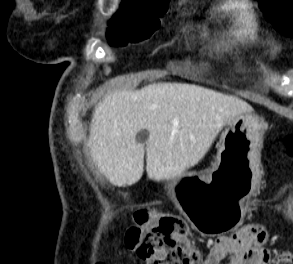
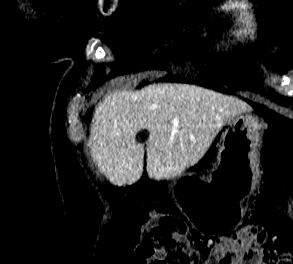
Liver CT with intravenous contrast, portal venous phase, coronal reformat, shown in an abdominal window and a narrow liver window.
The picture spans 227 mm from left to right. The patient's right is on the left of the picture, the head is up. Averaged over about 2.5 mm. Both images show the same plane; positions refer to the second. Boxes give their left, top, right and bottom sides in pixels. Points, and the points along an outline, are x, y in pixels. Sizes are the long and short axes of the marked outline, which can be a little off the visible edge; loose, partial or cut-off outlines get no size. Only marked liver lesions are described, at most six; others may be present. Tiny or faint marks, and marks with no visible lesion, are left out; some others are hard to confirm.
Findings: There is a hypoattenuating lesion in the liver, measuring about 13 by 10 mm. It is hypoattenuating to the liver parenchyma by about 110 HU (15 versus 125 HU). Its margin is well defined. Its outline runs through (141, 129) (146, 129) (149, 133) (148, 138) (143, 143) (137, 142) (135, 138) (136, 134).
Impression: Hypoattenuating lesion in the liver, 1.3 cm on this plane.